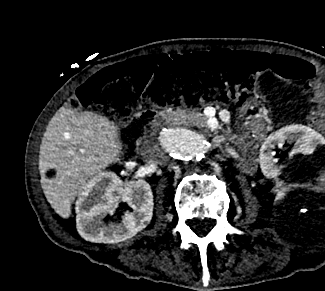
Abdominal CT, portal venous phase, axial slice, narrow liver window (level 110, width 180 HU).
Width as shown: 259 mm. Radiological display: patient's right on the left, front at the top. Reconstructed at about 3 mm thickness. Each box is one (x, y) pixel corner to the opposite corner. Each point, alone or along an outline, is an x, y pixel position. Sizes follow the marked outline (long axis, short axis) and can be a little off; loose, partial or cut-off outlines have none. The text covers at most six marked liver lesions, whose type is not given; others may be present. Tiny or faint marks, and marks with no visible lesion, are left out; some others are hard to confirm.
FINDINGS: There is a hypoattenuating focal lesion in the right lobe, measuring about 0.9 cm. Outline: 49,169 53,169 55,171 55,175 51,178 46,176 46,172.
IMPRESSION: Hypoattenuating focal lesion in the right lobe, up to 9 mm here.